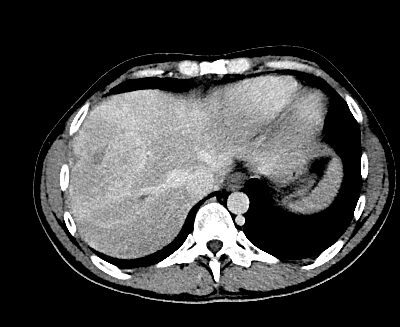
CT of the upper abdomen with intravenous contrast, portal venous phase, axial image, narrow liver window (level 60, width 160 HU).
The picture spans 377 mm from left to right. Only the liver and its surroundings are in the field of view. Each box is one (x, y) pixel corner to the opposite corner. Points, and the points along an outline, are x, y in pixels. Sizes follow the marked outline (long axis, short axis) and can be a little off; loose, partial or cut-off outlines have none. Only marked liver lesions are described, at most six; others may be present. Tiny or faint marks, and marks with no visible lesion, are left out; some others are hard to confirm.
A nearly isoattenuating mass is seen in the right liver lobe. It measures about 85 HU against about 90 HU in the liver around it. It lies at (103, 154).